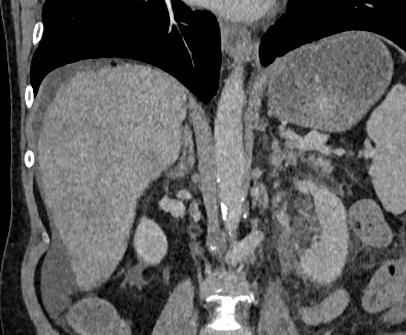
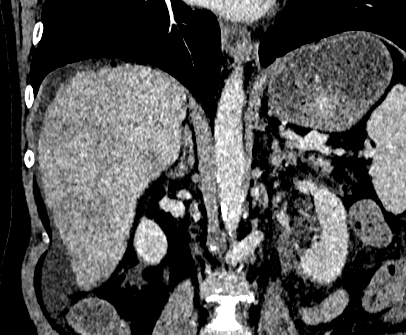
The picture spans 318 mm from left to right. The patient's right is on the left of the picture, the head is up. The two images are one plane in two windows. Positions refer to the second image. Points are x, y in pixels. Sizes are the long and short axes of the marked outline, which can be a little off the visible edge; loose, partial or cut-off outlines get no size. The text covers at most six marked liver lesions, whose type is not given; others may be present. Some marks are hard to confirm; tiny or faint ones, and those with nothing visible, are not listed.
CT of the upper abdomen, portal venous phase, coronal reconstruction, soft-tissue window, then liver window.
{"findings": "This plane shows a hypoattenuating lesion in the right liver lobe.", "position": "(153, 158).", "impression": "Hypoattenuating lesion in the right liver lobe on this plane."}